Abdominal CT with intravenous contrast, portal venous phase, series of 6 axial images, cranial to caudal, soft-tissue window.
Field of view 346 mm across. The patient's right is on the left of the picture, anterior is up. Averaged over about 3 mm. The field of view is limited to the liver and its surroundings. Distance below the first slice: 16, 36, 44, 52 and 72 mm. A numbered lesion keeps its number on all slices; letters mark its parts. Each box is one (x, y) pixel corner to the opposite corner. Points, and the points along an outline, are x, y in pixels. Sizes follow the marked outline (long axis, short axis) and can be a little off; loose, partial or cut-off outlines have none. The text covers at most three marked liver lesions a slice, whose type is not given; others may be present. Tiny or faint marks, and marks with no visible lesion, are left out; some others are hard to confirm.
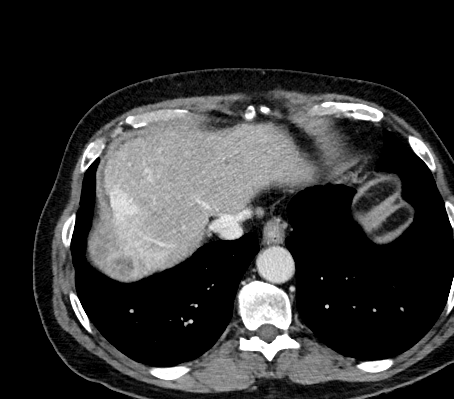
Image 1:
(1) This slice shows a lobulated hypoattenuating mass in the right hepatic lobe, posteriorly, subcapsular. It is hypoattenuating to the liver parenchyma by about 40 HU (70 versus 110 HU). It shows heterogeneous contrast enhancement, from about 50 to 115 HU. Location on the image: (122, 266).
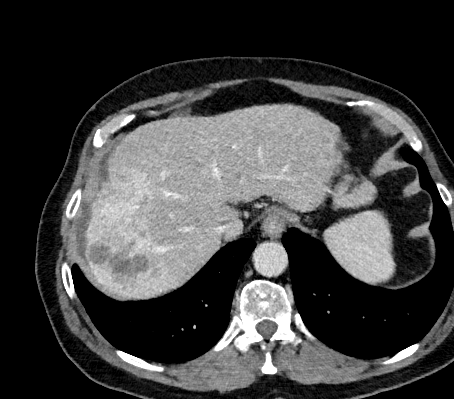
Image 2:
(1) Lobulated hypoattenuating, poorly enhancing mass in the right hepatic lobe, toward the back, about 48 by 23 mm overall. Its attenuation is about 60 HU; the adjacent liver is about 120 HU. Its outline is notched, as when neighboring lesions touch. Its outline runs through 96,243 107,246 112,253 123,252 130,256 144,255 148,259 148,267 146,270 139,272 131,282 119,282 114,279 111,270 106,263 96,264 89,259 88,249 91,245.
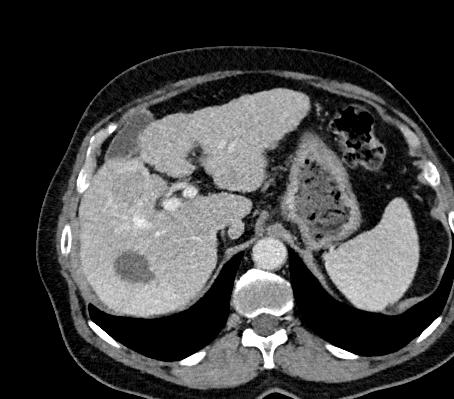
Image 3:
This slice shows at least two marked liver lesions. (2) Ovoid hypoattenuating lesion, 33 by 24 mm, in the right hepatic lobe, posteriorly, within (114, 251) to (154, 283). (3) Rounded hypoattenuating focal lesion, 28 by 24 mm, in the right lobe, within (111, 172) to (144, 205). Lesion 2 is hypoattenuating to the liver parenchyma by about 85 HU (30 versus 115 HU). It is well circumscribed.
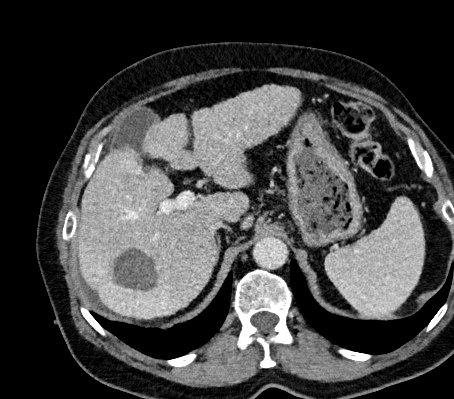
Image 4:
At least two marked liver lesions are seen on this slice. (2) 37 by 31 mm rounded hypoattenuating mass lesion in the right lobe, posteriorly, within (113, 249) to (157, 290). (3) Hypoattenuating lesion, in the right lobe, at (130, 182). This slice passes near its lower end. Lesion 2 measures about 30 HU against about 115 HU in the liver around it. It is well circumscribed.
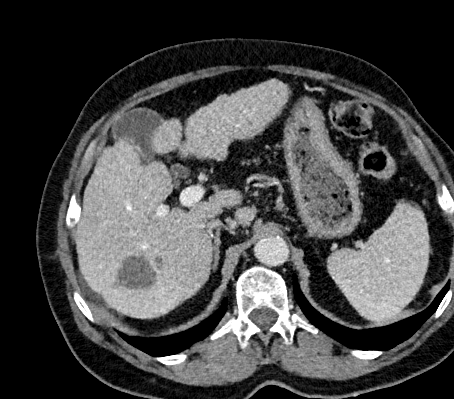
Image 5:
(2) There is a hypoattenuating mass lesion in the right hepatic lobe, toward the back, measuring about 35 by 27 mm. It is hypoattenuating to the liver parenchyma by about 80 HU (35 versus 115 HU). It is well defined. It lies within (117, 255) to (159, 288).
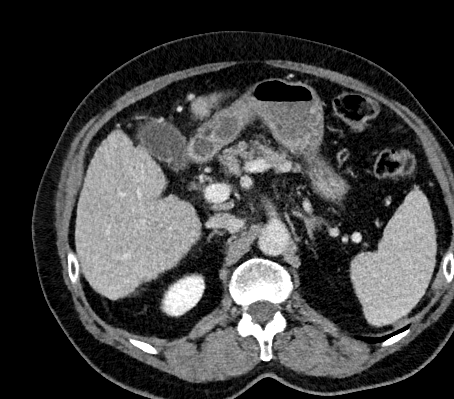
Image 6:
No marked lesion here. Liver attenuation is about 110 HU.
IMPRESSION: Three marked liver lesions are seen on these slices in the right lobe. The largest by volume is 3.7 x 3.2 x 3.5 cm in extent (transverse x anteroposterior x craniocaudal), about 19 mL.